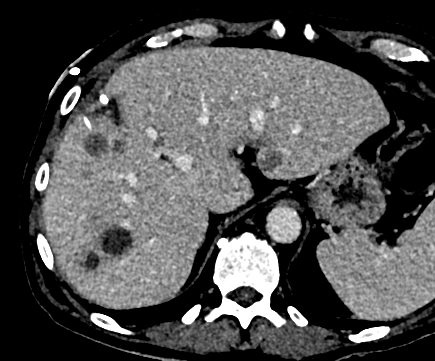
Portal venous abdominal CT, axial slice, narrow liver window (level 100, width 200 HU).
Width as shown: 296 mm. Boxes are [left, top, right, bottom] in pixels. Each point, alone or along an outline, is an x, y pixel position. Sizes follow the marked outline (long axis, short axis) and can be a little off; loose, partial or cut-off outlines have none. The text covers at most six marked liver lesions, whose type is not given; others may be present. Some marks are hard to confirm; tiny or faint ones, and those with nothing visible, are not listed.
{"findings": "This slice shows at least five marked areas, which belong to at least three liver lesions. (1a) Round hypoattenuating part, in the right liver lobe, toward the back, at (115, 242). It is larger on the slices above. (2) Oval hypoattenuating focal lesion, 1.8 x 1.3 cm, in the liver, within [259, 150, 282, 171]. (3a) Hypoattenuating, poorly enhancing part, in the right liver lobe, at (96, 144). This slice passes near its upper end. (1b) Rounded poorly enhancing, hypoattenuating part in the right lobe, posteriorly, at (92, 260). This slice passes near its lower end. (3b) Round hypoattenuating, poorly enhancing part in the right lobe, at (118, 146). This slice passes near its upper end.", "appearance": "Part 1a is hypoattenuating to the liver parenchyma by about 80 HU (30 versus 110 HU).", "impression": "Multiple liver lesions. All are hypoattenuating to the liver."}